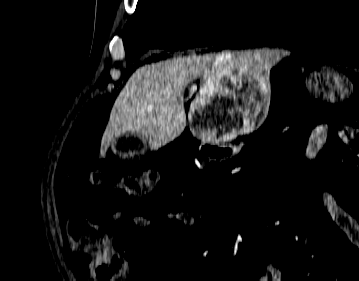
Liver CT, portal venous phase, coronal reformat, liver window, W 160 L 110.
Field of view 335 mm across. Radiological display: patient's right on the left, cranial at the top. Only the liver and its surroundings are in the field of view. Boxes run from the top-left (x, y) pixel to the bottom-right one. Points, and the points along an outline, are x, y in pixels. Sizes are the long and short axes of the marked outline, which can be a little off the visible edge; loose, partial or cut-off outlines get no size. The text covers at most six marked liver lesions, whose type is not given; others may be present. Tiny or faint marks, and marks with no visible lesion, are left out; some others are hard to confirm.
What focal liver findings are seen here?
A large lobulated hypoattenuating lesion is seen in the left liver lobe.
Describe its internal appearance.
It is hypoattenuating to the liver parenchyma by about 40 HU (75 versus 115 HU). It shows heterogeneous contrast enhancement, from about 40 to 135 HU. Its outline is notched, as when neighboring lesions touch.
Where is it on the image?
It lies at (239, 99).